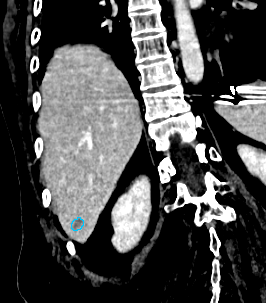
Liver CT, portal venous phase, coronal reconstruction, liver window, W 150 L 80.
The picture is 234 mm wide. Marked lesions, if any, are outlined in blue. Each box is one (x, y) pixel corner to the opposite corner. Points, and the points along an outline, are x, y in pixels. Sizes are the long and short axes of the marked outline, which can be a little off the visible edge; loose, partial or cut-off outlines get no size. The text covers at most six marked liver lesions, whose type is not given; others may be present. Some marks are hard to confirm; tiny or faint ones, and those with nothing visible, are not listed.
Description: Ovoid hypoattenuating lesion in the right lobe, about 11 x 8 mm. It is hypoattenuating to the liver parenchyma by about 30 HU (75 versus 105 HU).
Summary: Ovoid hypoattenuating lesion, 1.1 cm, in the right lobe.